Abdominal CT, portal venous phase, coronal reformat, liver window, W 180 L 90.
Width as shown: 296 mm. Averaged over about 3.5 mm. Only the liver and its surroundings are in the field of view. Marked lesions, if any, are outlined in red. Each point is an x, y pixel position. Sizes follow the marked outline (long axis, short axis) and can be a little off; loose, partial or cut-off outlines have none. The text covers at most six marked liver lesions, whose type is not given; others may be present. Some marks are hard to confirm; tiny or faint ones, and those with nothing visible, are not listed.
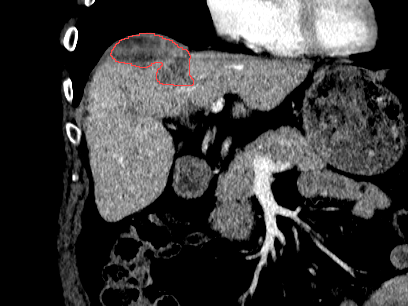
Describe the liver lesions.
There is a lobulated hypoattenuating mass mainly in the right lobe, subcapsular, measuring about 63 x 29 mm overall.
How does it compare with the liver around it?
Its attenuation is about 65 HU; the adjacent liver is about 105 HU. It may consist of adjoining lesions.